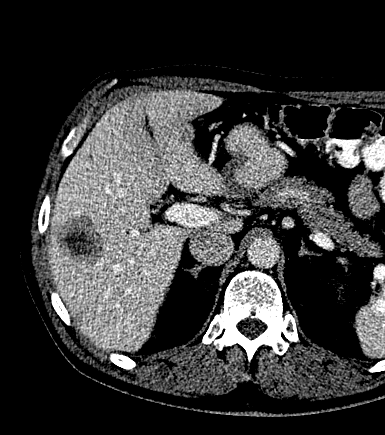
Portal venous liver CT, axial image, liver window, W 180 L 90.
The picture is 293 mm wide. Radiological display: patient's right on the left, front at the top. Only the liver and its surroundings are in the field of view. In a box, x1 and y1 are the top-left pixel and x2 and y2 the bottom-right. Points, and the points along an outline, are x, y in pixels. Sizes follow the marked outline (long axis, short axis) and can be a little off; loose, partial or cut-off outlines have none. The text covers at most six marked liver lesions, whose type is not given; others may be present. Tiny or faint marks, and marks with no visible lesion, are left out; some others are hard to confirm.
{"findings": "This slice shows a rounded hypoattenuating mass in the right hepatic lobe, about 38 by 33 mm.", "appearance": "Its attenuation is about 65 HU; the adjacent liver is about 110 HU. It is partially enhancing, ranging from about 20 to 90 HU.", "position": "Its outline runs through 80,216 85,216 89,218 95,225 103,239 103,253 94,262 87,262 71,257 60,247 58,241 58,232 62,226 69,220.", "impression": "Rounded hypoattenuating mass, 3.8 cm, in the right hepatic lobe."}